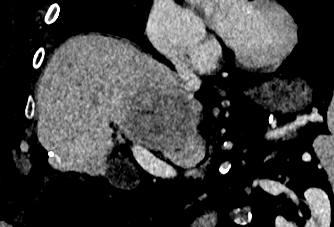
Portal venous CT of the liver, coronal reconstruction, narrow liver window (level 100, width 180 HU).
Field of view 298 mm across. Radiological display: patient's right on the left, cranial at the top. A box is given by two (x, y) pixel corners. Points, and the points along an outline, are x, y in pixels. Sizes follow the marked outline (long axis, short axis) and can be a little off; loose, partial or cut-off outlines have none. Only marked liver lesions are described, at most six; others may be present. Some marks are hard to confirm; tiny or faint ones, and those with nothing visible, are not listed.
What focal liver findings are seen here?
This plane shows a hypoattenuating lesion in the liver, about 6.4 x 6.1 cm.
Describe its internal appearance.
It is hypoattenuating to the liver parenchyma by about 20 HU (75 versus 95 HU).
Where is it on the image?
It lies within (125, 85)-(194, 150).